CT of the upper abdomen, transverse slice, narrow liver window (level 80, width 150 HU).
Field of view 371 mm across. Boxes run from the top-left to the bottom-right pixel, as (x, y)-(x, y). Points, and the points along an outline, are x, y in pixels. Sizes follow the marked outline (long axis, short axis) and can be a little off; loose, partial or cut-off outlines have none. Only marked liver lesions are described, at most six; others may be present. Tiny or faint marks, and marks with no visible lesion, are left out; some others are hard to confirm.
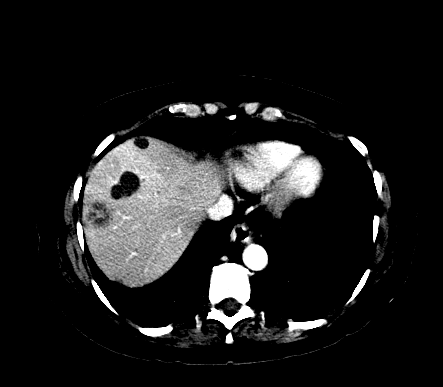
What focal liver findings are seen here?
This slice shows at least three marked liver lesions. (1) Hypoattenuating lesion, 27 by 19 mm, in the right hepatic lobe, within (111, 172)-(139, 198). (2) Hypoattenuating lesion, 23 by 20 mm, in the right hepatic lobe, within (87, 202)-(111, 226). (3) 12 by 11 mm round hypoattenuating lesion in the liver, within (134, 135)-(148, 148).
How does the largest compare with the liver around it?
Lesion 1's attenuation is about 5 HU; the adjacent liver is about 115 HU. Its margin is well defined.